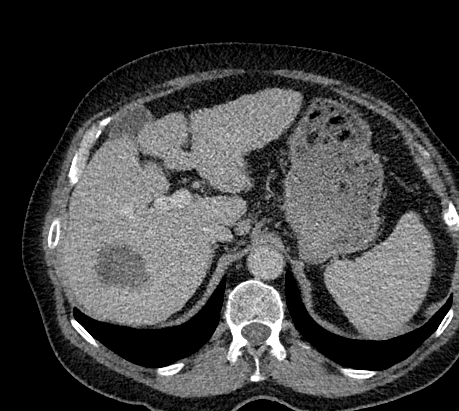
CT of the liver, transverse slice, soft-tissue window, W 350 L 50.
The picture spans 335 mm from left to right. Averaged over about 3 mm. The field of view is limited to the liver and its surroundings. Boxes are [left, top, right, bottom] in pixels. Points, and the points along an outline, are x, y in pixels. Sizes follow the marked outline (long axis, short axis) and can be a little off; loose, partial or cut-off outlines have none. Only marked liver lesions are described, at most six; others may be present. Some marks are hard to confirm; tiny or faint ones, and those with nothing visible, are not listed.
{"findings": "A hypoattenuating lesion is seen in the right lobe, posteriorly; it measures about 43 x 33 mm on this slice.", "appearance": "Its attenuation is about 30 HU; the adjacent liver is about 85 HU.", "position": "[94, 244, 148, 289].", "impression": "Hypoattenuating lesion in the right lobe, up to 4.3 cm here."}